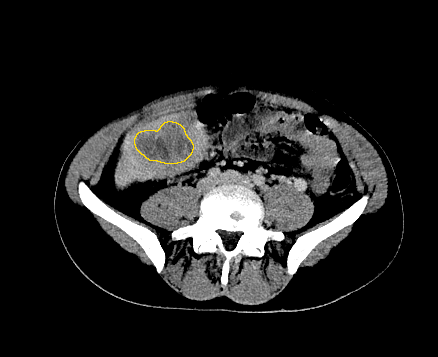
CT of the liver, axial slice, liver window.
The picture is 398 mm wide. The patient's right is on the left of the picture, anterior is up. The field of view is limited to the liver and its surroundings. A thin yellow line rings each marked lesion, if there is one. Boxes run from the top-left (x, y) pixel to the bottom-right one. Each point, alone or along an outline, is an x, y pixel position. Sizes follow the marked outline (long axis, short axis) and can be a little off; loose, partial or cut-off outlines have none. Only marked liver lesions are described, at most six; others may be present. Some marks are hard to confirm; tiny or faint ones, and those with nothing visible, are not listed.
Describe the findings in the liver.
This slice shows an ovoid hypoattenuating mass lesion mostly in the right hepatic lobe, about 53 by 37 mm.
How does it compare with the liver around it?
Its attenuation is about 50 HU; the adjacent liver is about 70 HU.